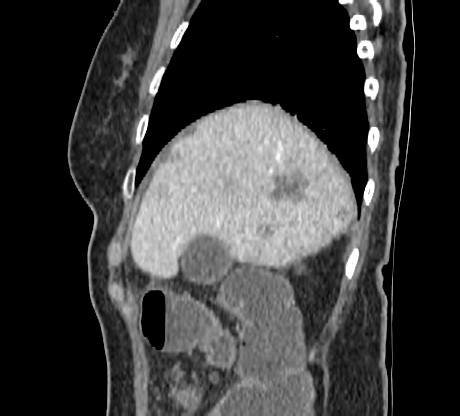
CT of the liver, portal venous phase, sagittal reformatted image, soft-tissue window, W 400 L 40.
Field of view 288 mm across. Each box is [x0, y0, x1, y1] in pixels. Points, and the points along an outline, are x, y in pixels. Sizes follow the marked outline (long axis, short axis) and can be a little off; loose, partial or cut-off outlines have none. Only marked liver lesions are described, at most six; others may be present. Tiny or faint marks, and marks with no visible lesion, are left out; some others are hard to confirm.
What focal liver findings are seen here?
Five focal liver lesions are marked on this plane. (1) Rounded hypoattenuating focal lesion, 25 x 23 mm, in the right liver lobe, toward the back, within [271, 170, 307, 204]. (2) Hypoattenuating lesion in the right liver lobe, at (264, 232). (3) Hypoattenuating lesion, in the right hepatic lobe, at (229, 181). Only its margin lies in this plane. (4) 7 x 5 mm hypoattenuating lesion in the right hepatic lobe, abutting the liver capsule, within [185, 128, 194, 137]. (5) Hypoattenuating lesion, in the right liver lobe, toward the front, subcapsular, at (163, 158). Lesion 4 is too small to characterize.
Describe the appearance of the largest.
Lesion 1 is hypoattenuating to the liver parenchyma by about 70 HU (55 versus 125 HU). It is partially enhancing, ranging from about 20 to 85 HU.